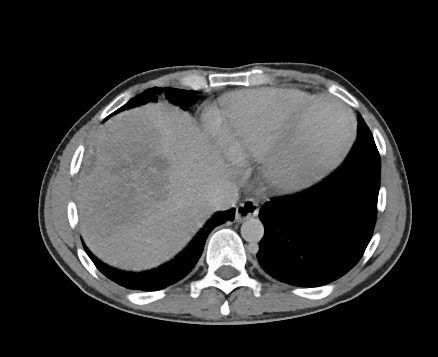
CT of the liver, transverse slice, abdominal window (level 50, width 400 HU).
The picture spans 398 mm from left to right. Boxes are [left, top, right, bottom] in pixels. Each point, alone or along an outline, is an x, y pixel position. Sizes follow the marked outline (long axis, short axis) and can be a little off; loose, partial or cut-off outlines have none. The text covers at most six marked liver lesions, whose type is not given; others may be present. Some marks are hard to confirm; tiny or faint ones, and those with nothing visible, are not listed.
On this image: An oval hypoattenuating lesion is seen mostly in the right hepatic lobe; it measures about 120 by 79 mm on this slice. Its attenuation is about 55 HU; the adjacent liver is about 75 HU. Its edge follows 129,113 148,117 159,131 158,151 169,162 168,194 165,200 157,203 136,223 124,226 107,237 98,238 89,234 85,229 83,217 83,179 88,160 100,136 109,128 116,126 117,121.
Conclusion: Oval hypoattenuating lesion mostly in the right hepatic lobe, 12.0 cm on this slice.